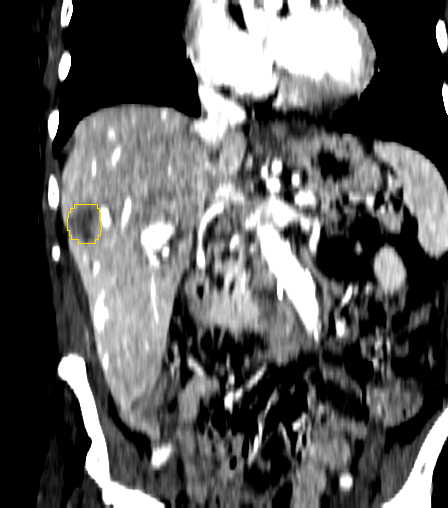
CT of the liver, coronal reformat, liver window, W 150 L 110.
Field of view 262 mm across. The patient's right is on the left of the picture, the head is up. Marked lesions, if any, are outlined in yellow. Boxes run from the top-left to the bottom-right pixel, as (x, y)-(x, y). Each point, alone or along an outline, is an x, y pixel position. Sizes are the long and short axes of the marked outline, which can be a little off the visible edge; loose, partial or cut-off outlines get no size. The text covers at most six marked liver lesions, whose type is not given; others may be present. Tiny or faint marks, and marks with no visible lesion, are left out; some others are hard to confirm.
FINDINGS: There is a hypoattenuating lesion in the right lobe, measuring about 24 x 20 mm. It is hypoattenuating to the liver parenchyma by about 50 HU (85 versus 135 HU).
IMPRESSION: Hypoattenuating lesion in the right lobe, up to 2.4 cm here.